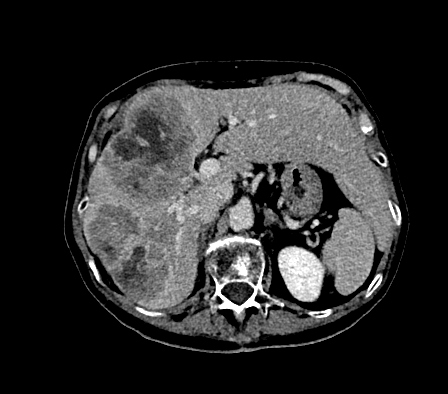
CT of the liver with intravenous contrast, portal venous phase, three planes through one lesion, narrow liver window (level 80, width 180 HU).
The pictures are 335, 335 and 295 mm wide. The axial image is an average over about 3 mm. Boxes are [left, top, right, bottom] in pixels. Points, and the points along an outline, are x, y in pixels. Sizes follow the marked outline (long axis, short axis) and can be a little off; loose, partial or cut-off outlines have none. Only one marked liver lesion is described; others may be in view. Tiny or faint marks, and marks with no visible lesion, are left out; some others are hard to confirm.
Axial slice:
This slice shows a hypoattenuating lesion in the liver, about 83 x 66 mm. It measures about 60 HU against about 90 HU in the liver around it. It enhances only in part, measuring from about 25 to 80 HU. Its bounding box is [102, 93, 194, 202].
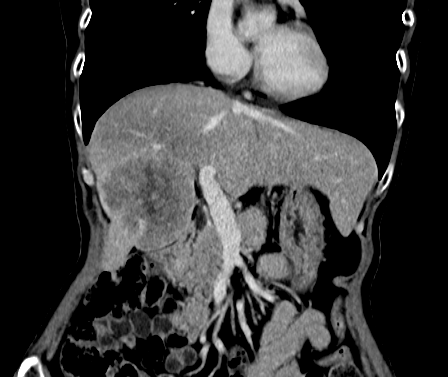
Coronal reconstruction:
72 x 64 mm. It lies within [103, 156, 191, 249].
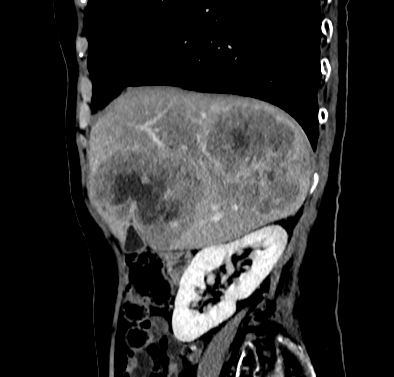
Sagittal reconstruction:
82 x 69 mm. Location on the image: [93, 148, 202, 249].
Impression: The lesion has a longest axial diameter of 84 mm over all slices, spans 77 mm from top to bottom and holds about 160 mL.